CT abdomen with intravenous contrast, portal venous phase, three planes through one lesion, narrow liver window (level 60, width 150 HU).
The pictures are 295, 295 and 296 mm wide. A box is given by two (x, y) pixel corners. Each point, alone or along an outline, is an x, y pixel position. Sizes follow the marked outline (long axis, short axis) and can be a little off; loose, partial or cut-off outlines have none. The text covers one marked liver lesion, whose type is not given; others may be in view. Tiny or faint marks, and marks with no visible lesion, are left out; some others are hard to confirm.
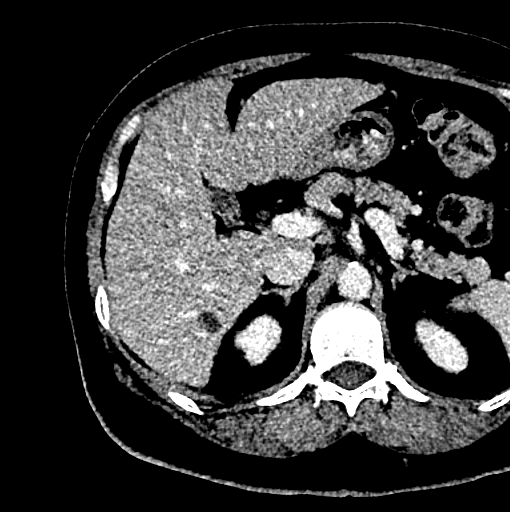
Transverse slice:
Ovoid hypoattenuating lesion in the right hepatic lobe, about 14 x 11 mm. It is hypoattenuating to the liver parenchyma by about 70 HU (10 versus 80 HU). Its margin is well defined. Outline: (204, 312) (213, 314) (219, 321) (220, 326) (216, 331) (209, 332) (199, 325) (198, 317).
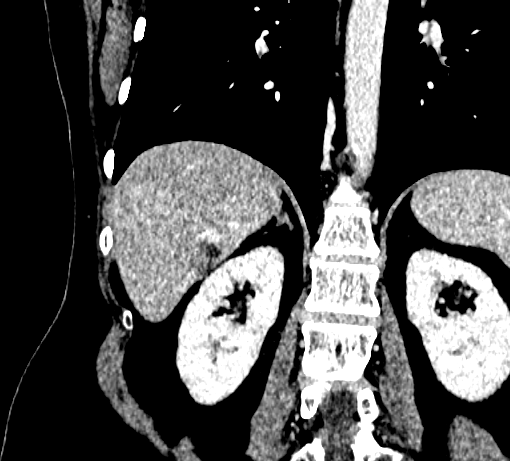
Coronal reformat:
Position: (208, 253).
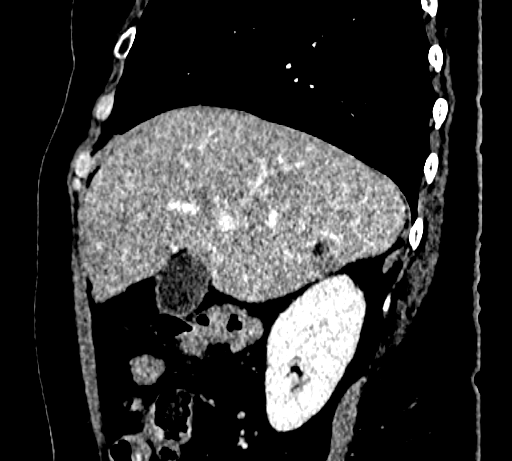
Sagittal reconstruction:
18 x 10 mm. Outline: (317, 242) (326, 242) (328, 245) (334, 259) (332, 269) (320, 269) (318, 258) (315, 257) (312, 251).
Impression: Ovoid hypoattenuating lesion in the right hepatic lobe.